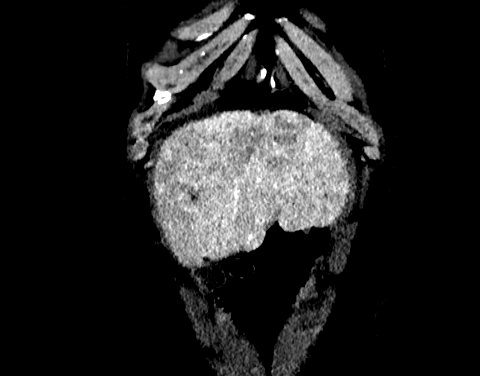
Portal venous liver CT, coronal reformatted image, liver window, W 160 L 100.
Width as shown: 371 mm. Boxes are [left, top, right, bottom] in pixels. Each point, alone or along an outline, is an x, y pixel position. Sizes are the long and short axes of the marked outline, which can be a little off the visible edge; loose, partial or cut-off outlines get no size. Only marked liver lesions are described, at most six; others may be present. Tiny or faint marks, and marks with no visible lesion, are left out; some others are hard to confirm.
Findings: This plane shows at least two marked liver lesions. (1) Large hypoattenuating lesion in the left hepatic lobe, at (244, 141). (2) Hypoattenuating lesion, 3 mm, in the left lobe, within [204, 257, 208, 260]. At this size, lesion 2 is too small to characterize. Lesion 1's attenuation is about 110 HU; the adjacent liver is about 135 HU. It may consist of adjoining lesions.
IMPRESSION: Multiple liver lesions in the left lobe.